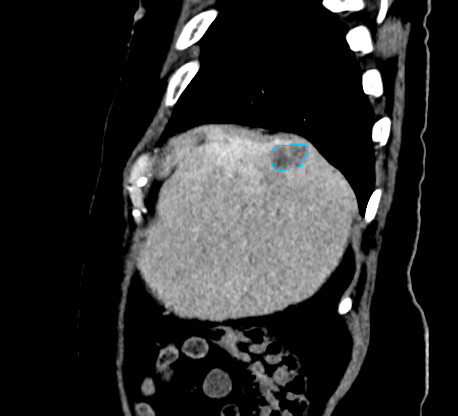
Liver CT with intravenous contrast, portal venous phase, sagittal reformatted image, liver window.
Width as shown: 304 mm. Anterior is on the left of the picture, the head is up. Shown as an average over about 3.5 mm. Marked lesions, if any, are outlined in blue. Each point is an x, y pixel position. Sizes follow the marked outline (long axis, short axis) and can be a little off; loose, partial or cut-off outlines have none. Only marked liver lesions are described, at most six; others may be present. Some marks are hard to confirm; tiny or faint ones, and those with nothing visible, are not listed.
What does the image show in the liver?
An ovoid hypoattenuating lesion is seen in the right lobe; it measures about 2.5 x 1.6 cm on this plane.
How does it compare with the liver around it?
It is hypoattenuating to the liver parenchyma by about 40 HU (60 versus 100 HU).